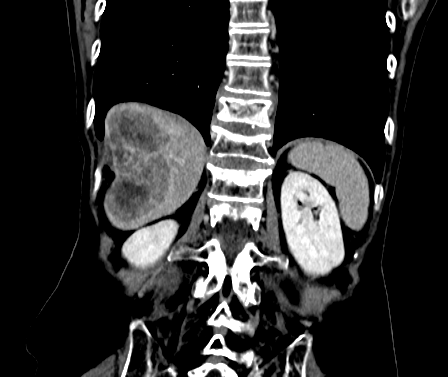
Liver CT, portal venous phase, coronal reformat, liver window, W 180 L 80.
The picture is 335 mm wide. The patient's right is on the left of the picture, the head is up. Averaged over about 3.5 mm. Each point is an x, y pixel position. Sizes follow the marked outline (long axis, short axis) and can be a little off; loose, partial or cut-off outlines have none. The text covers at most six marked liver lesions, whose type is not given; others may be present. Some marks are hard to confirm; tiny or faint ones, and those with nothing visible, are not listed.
FINDINGS: This plane shows a large lobulated hypoattenuating lesion in the right lobe, subcapsular. It is hypoattenuating to the liver parenchyma by about 25 HU (65 versus 90 HU). Its outline is notched, as when neighboring lesions touch. Position: (144, 173).
Impression: Large lobulated hypoattenuating lesion in the right lobe on this plane.